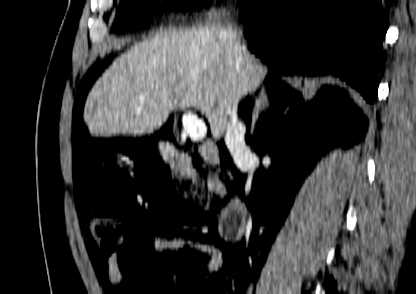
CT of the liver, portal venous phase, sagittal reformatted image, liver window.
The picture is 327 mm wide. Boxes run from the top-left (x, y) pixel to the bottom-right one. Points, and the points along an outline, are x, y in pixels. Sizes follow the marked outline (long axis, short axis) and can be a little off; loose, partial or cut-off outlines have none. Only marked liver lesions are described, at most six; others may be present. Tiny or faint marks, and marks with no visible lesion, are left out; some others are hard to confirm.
- Findings: This plane shows a mildly hypoattenuating lesion mostly in the left hepatic lobe.
- Appearance: It measures about 75 HU against about 85 HU in the liver around it.
- Position: (173, 82).
- Impression: Mildly hypoattenuating lesion mostly in the left hepatic lobe.